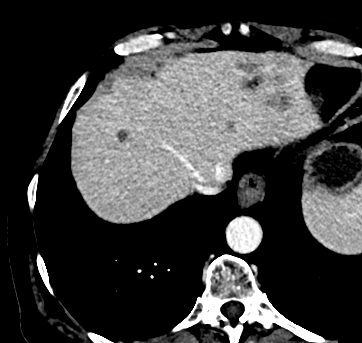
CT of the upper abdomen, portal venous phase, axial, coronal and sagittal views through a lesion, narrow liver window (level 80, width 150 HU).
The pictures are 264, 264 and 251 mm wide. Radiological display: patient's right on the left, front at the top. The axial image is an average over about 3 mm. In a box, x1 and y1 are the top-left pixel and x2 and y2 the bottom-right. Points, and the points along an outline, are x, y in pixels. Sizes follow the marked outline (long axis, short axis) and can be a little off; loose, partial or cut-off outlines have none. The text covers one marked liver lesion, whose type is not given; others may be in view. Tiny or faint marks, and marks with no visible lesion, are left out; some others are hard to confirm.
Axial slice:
A rounded hypoattenuating lesion is seen in the left hepatic lobe; it measures about 18 x 16 mm on this slice. Its attenuation is about 80 HU; the adjacent liver is about 100 HU. Its bounding box is x1=267 y1=89 x2=290 y2=110.
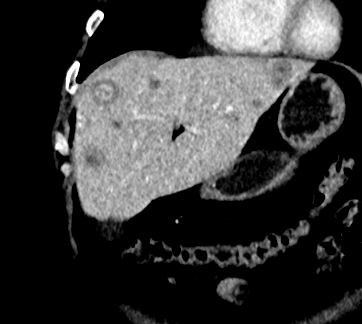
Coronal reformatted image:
22 x 16 mm. Location on the image: x1=268 y1=59 x2=290 y2=87.
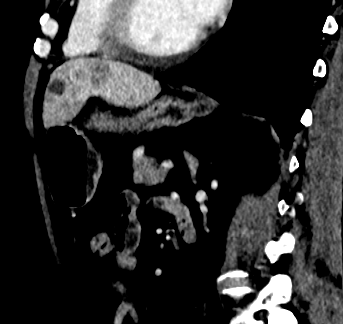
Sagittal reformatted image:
22 x 17 mm. It lies within x1=88 y1=59 x2=110 y2=87.
Conclusion: The lesion spans 18 mm transverse, 17 mm anteroposterior and 21 mm craniocaudal, volume about 3 mL.